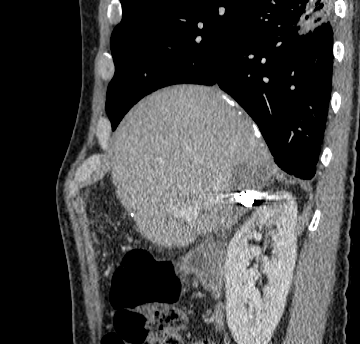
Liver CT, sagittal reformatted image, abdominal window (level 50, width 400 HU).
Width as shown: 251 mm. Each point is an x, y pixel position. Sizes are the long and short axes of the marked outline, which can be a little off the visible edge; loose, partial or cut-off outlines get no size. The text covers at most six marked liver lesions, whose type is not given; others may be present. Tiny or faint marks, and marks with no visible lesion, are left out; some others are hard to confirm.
An ovoid hypoattenuating focal lesion is seen in the right lobe, toward the back; it measures about 2.8 x 2.0 cm on this plane. Its attenuation is about 45 HU; the adjacent liver is about 85 HU.